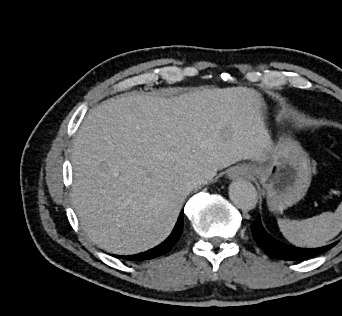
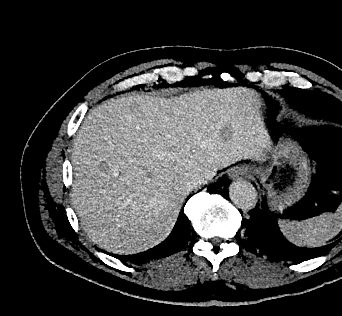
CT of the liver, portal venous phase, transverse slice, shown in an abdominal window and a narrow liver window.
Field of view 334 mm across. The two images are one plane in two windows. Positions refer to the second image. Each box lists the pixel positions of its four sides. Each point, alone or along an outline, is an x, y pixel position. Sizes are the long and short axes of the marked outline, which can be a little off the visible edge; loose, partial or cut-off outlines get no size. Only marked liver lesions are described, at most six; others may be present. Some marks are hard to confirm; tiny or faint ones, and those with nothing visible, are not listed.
Findings: This slice shows at least three marked liver lesions. (1) Rounded hypoattenuating focal lesion, 17 x 14 mm, in the left hepatic lobe, outline (226, 125) (229, 125) (231, 127) (232, 136) (230, 139) (224, 141) (220, 139) (218, 133) (219, 130) (223, 126). (2) Rounded hypoattenuating focal lesion, 11 x 9 mm, in the right liver lobe, outline (101, 162) (105, 162) (108, 166) (108, 169) (105, 172) (100, 170) (99, 168) (99, 164). (3) Hypoattenuating lesion, 4 mm, in the right hepatic lobe, within left=148, top=173, right=150, bottom=176. At this size, lesion 3 is too small to characterize. Lesion 1 is hypoattenuating to the liver parenchyma by about 20 HU (75 versus 95 HU).
Impression: Multiple liver lesions in both lobes, up to 1.7 cm here. All are hypoattenuating to the liver.